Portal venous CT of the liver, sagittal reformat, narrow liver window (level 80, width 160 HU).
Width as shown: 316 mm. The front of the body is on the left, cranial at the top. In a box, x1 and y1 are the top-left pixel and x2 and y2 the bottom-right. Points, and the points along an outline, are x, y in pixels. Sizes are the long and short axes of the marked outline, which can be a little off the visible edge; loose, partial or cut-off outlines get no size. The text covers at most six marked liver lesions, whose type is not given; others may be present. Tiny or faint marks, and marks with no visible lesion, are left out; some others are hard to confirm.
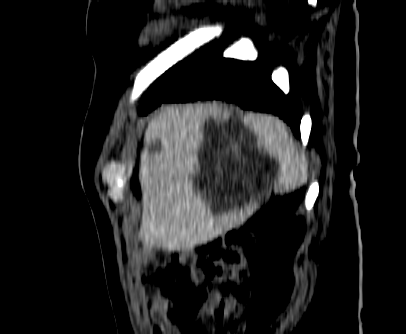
{"findings": "Two focal liver lesions are marked on this plane. (1) 8.0 x 6.5 cm hypoattenuating mass lesion in the right hepatic lobe, within x1=192 y1=116 x2=278 y2=214. (2) Hypoattenuating, poorly enhancing lesion, 1.2 x 0.9 cm, in the right lobe, within x1=150 y1=138 x2=161 y2=153.", "appearance": "Lesion 1's attenuation is about 30 HU; the adjacent liver is about 90 HU.", "impression": "Multiple liver lesions in the right lobe, up to 8.0 cm here."}